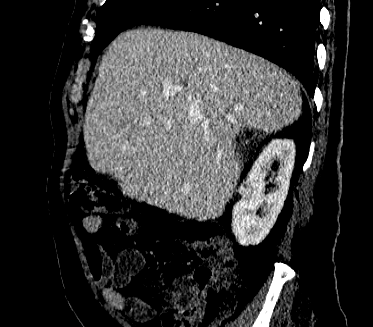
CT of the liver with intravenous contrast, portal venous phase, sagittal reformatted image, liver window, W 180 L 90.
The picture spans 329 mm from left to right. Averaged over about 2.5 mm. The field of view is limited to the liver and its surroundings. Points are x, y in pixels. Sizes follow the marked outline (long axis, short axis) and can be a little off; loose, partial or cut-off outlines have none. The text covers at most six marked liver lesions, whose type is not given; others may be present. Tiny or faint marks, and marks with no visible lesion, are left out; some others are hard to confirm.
On this image: This plane shows a hypoattenuating lesion in the right lobe, toward the back. It is hypoattenuating to the liver parenchyma by about 65 HU (30 versus 95 HU). It could be a cluster of lesions or two adjacent lesions that have merged. It is well defined. Position: (243, 141).
Impression: Hypoattenuating lesion in the right lobe.